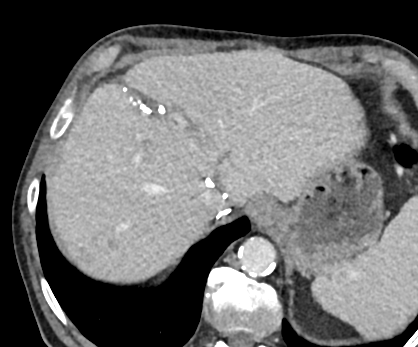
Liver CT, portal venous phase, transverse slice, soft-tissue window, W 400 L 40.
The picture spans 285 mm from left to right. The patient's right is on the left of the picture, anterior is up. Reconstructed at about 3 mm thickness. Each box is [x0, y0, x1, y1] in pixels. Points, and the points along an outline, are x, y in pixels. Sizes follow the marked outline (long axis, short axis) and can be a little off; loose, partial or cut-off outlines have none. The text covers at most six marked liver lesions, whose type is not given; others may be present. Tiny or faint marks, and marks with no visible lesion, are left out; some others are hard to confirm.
Hypoattenuating lesion in the right lobe, toward the back. Position: (111, 243).